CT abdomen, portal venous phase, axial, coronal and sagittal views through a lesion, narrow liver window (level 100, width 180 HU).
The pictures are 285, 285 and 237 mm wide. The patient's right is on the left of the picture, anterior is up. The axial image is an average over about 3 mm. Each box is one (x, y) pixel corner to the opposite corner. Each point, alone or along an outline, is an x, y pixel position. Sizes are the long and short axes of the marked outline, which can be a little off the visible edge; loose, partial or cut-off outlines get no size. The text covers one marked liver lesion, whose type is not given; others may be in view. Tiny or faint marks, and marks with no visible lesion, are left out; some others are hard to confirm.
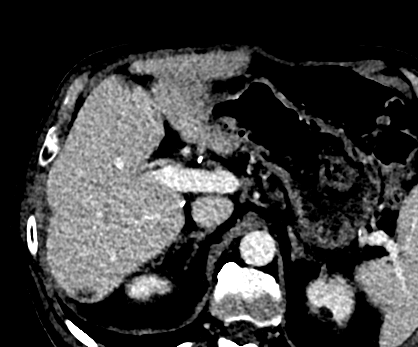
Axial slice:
This slice shows a hypoattenuating, poorly enhancing lesion in the right liver lobe, toward the back, subcapsular, about 14 x 10 mm. It measures about 55 HU against about 120 HU in the liver around it. Its bounding box is (76, 287) to (95, 300).
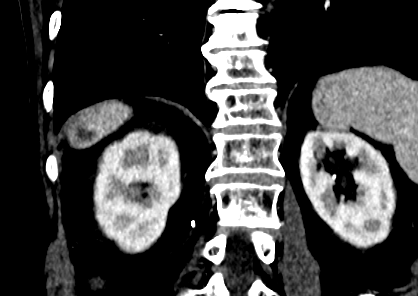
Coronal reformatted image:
14 x 10 mm. It lies within (76, 128) to (95, 141).
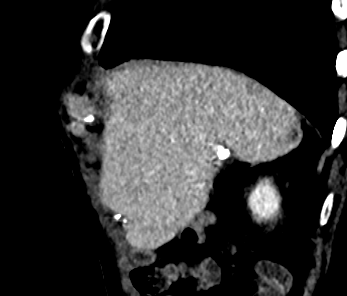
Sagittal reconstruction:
10 x 9 mm. It lies within (287, 128) to (300, 141).
Impression: The lesion has a longest axial diameter of 14 mm over all slices, spans 10 mm from top to bottom and holds about 0.66 mL.